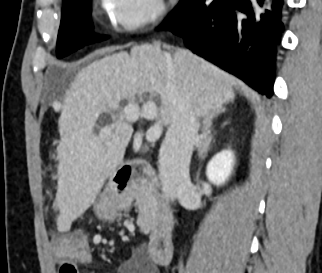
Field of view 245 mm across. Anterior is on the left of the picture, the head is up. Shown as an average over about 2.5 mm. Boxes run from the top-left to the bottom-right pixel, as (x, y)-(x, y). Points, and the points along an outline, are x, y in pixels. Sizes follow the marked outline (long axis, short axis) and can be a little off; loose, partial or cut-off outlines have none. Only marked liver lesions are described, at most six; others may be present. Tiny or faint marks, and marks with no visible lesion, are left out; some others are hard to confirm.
Liver CT, portal venous phase, sagittal reformatted image, soft-tissue window.
Findings: There is an oval hypoattenuating lesion in the liver, measuring about 19 by 11 mm. It measures about 15 HU against about 110 HU in the liver around it. It is well defined. It lies within (94, 112)-(112, 134).
Conclusion: Oval hypoattenuating lesion in the liver, 1.9 cm on this plane.